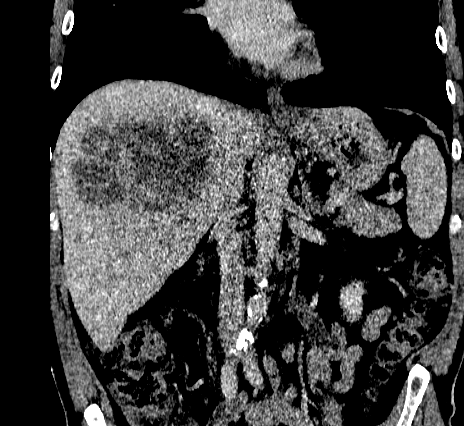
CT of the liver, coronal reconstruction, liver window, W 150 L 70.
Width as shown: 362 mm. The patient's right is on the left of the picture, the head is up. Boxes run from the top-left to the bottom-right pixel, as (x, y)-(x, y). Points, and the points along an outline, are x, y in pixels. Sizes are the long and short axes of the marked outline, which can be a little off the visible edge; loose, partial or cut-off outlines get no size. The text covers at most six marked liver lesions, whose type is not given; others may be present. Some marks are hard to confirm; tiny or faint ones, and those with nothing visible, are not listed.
Description: This plane shows a hypoattenuating mass lesion in the right liver lobe, about 116 by 84 mm. Its attenuation is about 45 HU; the adjacent liver is about 80 HU. Outline: (187, 113) (205, 120) (209, 125) (212, 150) (209, 177) (201, 184) (193, 199) (174, 206) (154, 219) (144, 211) (132, 208) (127, 199) (116, 201) (105, 208) (85, 203) (78, 194) (72, 170) (76, 161) (87, 156) (81, 147) (81, 137) (87, 128) (151, 120) (174, 123).
IMPRESSION: Hypoattenuating mass lesion in the right liver lobe, 11.6 cm on this plane.